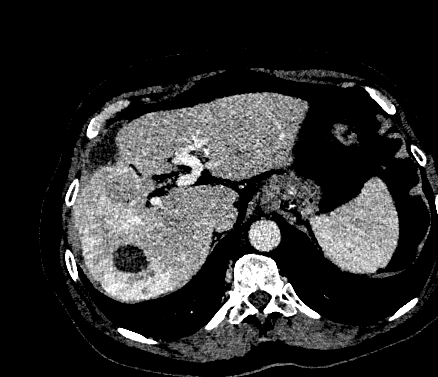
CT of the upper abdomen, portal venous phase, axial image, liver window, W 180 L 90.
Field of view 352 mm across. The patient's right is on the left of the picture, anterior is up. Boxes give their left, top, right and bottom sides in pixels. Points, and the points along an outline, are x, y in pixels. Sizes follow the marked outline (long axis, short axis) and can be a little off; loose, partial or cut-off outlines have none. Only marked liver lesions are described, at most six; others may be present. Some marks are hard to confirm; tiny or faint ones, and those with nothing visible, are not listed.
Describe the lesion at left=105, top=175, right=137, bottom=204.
Round hypoattenuating focal lesion in the right liver lobe, about 27 by 25 mm. It measures about 95 HU against about 115 HU in the liver around it.
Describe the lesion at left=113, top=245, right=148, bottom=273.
Hypoattenuating lesion in the right hepatic lobe, toward the back, about 30 by 23 mm. It measures about 20 HU against about 115 HU in the liver around it. It is well defined.